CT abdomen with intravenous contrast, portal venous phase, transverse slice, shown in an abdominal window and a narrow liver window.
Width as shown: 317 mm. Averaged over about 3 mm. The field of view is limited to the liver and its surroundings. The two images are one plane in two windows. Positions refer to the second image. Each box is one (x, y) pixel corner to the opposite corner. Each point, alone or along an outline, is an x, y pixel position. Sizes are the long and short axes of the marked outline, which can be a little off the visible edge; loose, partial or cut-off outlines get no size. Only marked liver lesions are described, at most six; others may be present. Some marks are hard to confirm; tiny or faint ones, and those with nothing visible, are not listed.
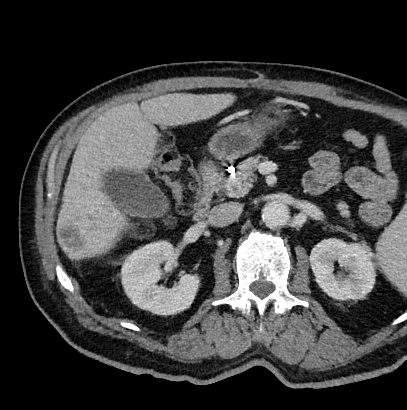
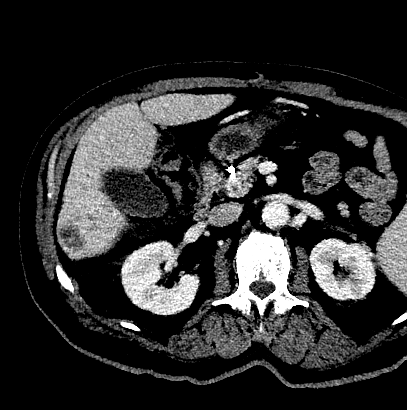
On this image: Oval hypoattenuating, poorly enhancing lesion in the right liver lobe. This slice passes near its lower end. It is hypoattenuating to the liver parenchyma by about 50 HU (45 versus 95 HU). Position: (70, 237).
IMPRESSION: Oval hypoattenuating, poorly enhancing lesion in the right liver lobe on this slice.